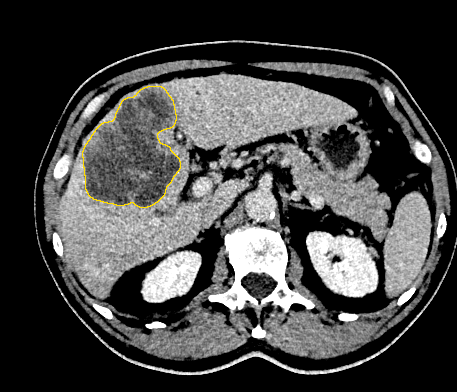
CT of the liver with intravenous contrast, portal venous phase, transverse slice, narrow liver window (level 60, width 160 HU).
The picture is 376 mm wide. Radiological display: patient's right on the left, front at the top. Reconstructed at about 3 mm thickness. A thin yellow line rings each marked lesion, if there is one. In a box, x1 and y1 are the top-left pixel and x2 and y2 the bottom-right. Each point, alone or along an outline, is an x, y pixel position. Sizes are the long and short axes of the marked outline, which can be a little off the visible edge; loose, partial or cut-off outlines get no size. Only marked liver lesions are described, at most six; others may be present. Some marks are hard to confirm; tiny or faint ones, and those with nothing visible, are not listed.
Poorly enhancing, hypoattenuating mass mostly in the right hepatic lobe, about 107 by 75 mm. It is hypoattenuating to the liver parenchyma by about 50 HU (35 versus 85 HU).